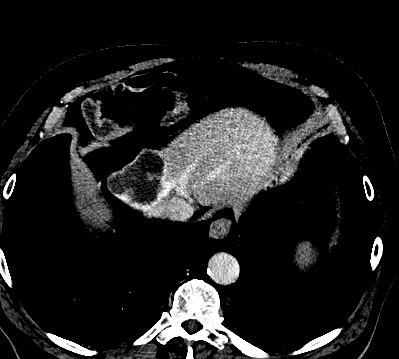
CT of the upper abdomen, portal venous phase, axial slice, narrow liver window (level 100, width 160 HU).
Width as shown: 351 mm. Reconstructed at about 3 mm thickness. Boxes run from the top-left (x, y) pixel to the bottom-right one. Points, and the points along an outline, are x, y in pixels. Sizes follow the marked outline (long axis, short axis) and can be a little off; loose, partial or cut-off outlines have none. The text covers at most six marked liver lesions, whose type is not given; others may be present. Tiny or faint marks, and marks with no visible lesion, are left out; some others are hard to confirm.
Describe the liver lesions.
There is a hypoattenuating, poorly enhancing mass lesion in the liver, subcapsular, measuring about 52 x 38 mm.
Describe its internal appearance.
It is hypoattenuating to the liver parenchyma by about 80 HU (35 versus 115 HU).
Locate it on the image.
Its bounding box is (108, 152) to (163, 204).